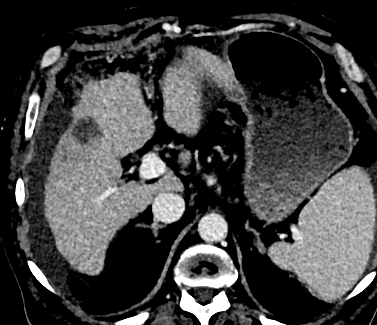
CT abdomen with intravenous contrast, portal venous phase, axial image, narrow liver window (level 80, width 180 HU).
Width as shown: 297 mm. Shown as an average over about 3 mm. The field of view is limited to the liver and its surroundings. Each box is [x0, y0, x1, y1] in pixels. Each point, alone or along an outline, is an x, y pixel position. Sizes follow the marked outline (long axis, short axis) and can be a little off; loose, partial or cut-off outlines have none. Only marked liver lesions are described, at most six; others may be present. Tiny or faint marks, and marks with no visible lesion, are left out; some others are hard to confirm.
Description: This slice shows a round poorly enhancing, hypoattenuating focal lesion mainly in the right lobe, about 2.4 x 2.2 cm. Its attenuation is about 40 HU; the adjacent liver is about 90 HU. Position: [71, 117, 101, 144].
Summary: Round poorly enhancing, hypoattenuating focal lesion, 2.4 cm, mainly in the right lobe.